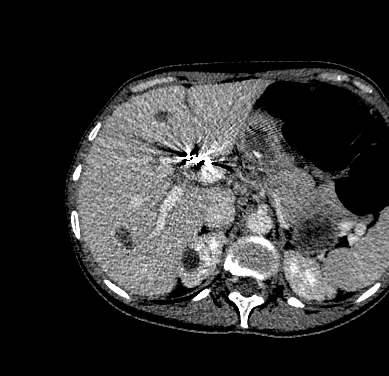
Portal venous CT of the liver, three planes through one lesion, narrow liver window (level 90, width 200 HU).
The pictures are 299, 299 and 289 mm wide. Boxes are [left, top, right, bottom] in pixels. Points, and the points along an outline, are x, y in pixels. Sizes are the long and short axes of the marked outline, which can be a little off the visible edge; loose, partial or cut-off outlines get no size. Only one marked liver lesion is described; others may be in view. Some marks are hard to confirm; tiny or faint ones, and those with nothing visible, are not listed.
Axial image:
There is an ovoid poorly enhancing, hypoattenuating lesion in the right lobe, toward the back, measuring about 18 by 12 mm. It is hypoattenuating to the liver parenchyma by about 50 HU (50 versus 100 HU). Outline: 120,227 123,227 130,232 132,241 130,247 121,244 116,239 115,231.
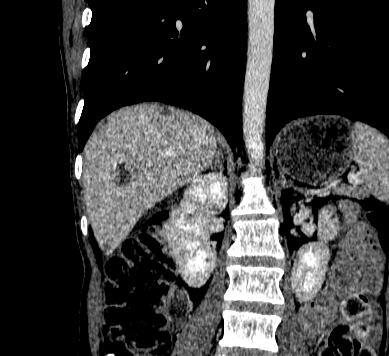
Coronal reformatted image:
17 by 13 mm. Outline: 120,164 122,164 130,172 131,181 127,185 118,185 116,183 116,171 118,165.
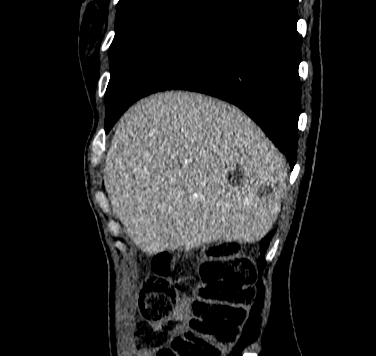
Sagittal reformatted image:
17 by 14 mm. Its edge follows 237,164 243,172 244,180 241,185 232,185 229,183 227,175 228,172.
Conclusion: The lesion spans 15 mm transverse, 16 mm anteroposterior and 17 mm craniocaudal, volume about 1.6 mL.